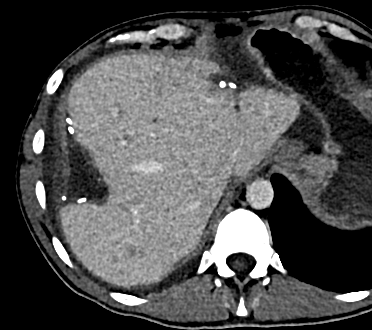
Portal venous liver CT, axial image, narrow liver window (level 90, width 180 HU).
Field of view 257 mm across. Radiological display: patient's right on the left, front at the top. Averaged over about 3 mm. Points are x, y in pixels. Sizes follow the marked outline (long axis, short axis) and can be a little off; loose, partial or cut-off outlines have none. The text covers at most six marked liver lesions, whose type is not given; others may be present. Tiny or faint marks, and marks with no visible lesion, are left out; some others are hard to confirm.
Findings: There is a hypoattenuating lesion in the right lobe, toward the back. Location on the image: (132, 251).
IMPRESSION: Hypoattenuating lesion in the right lobe on this slice.